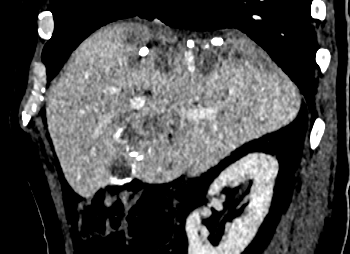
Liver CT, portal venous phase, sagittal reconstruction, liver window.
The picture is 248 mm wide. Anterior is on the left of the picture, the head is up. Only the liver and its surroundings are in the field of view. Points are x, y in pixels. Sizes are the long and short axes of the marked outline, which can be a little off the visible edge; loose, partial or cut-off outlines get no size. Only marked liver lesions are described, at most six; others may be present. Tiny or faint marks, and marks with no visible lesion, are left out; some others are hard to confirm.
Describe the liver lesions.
At least two marked liver lesions are seen on this plane. (1) Large lobulated hypoattenuating lesion mainly in the right lobe, subcapsular, at (166, 48). (2) Hypoattenuating lesion, in the liver, at (144, 135).
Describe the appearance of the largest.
Lesion 1 measures about 70 HU against about 105 HU in the liver around it. Its attenuation is heterogeneous, from about 30 to 115 HU. It could be a cluster of lesions or two adjacent lesions that have merged. A markedly hyperattenuating focus of over 1000 HU lies within it.